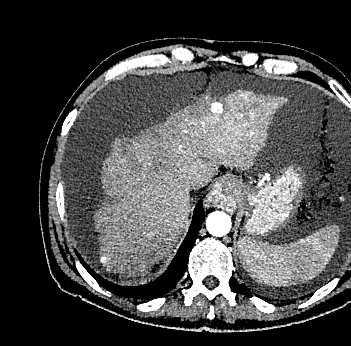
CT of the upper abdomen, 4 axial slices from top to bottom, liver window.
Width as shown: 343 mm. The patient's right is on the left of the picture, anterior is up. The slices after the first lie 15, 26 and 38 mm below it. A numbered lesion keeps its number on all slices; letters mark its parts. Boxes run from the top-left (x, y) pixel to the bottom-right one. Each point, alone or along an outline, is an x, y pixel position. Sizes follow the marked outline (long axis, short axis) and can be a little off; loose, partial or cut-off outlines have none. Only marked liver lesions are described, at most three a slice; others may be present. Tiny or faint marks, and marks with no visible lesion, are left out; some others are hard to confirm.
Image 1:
This slice shows at least two marked liver lesions. (1) Rounded hyperattenuating lesion in the left liver lobe, at (216, 107). This slice passes near its upper end. (2) 6 mm hyperattenuating focal lesion in the right hepatic lobe, within (101, 257) to (106, 262). At this size, lesion 2 is too small to characterize.
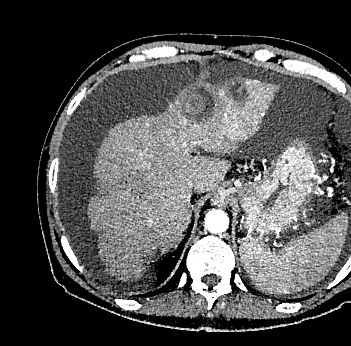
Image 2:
Two marked liver lesions are seen on this slice. (1) 37 x 36 mm hypoattenuating lesion in the left liver lobe, within (179, 86) to (214, 122). (3) 22 x 19 mm rounded hypoattenuating focal lesion in the left hepatic lobe, within (228, 82) to (248, 103). Lesion 1's attenuation is about 30 HU; the adjacent liver is about 55 HU.
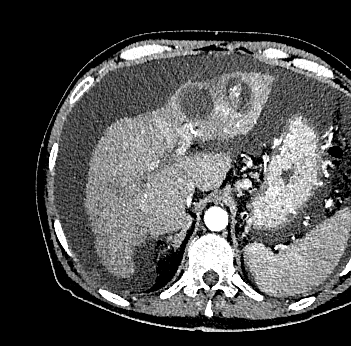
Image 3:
This slice shows two marked liver lesions. (1) Round hypoattenuating lesion, 38 x 33 mm, in the left hepatic lobe, within (178, 85) to (213, 120). (3) 36 x 27 mm hypoattenuating mass lesion in the left hepatic lobe, within (225, 78) to (252, 112). Lesion 1 is hypoattenuating to the liver parenchyma by about 30 HU (20 versus 50 HU).
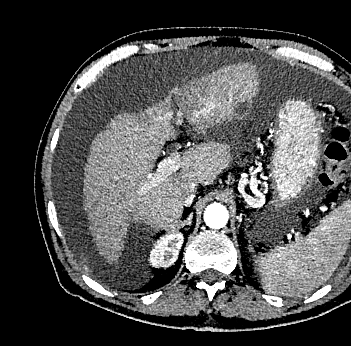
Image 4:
(3) This slice shows a hypoattenuating lesion in the left hepatic lobe. This slice passes near its lower end. It is hypoattenuating to the liver parenchyma by about 30 HU (20 versus 50 HU). Position: (241, 104).
Summary: These slices show three marked liver lesions in both lobes. The largest has a longest axial diameter of 39 mm over all slices, spans 45 mm from top to bottom and holds about 28 mL.